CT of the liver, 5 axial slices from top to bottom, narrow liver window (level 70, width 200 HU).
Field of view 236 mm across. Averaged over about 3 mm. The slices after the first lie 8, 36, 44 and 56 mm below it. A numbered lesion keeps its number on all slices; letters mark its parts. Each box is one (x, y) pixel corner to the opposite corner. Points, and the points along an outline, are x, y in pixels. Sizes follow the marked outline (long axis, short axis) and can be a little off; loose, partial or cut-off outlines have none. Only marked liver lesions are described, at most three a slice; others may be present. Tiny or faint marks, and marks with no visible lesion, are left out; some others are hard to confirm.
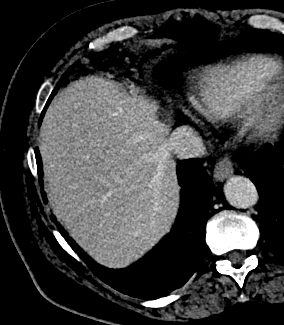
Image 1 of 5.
(1) There is a rounded hypoattenuating focal lesion in the liver, measuring about 14 by 12 mm. It is hypoattenuating to the liver parenchyma by about 70 HU (15 versus 85 HU). Position: (156, 109) to (171, 122).
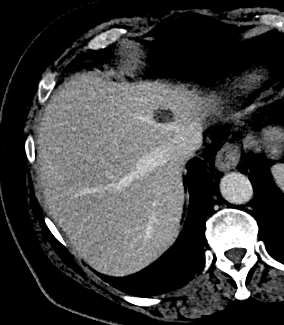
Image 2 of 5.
(1) Hypoattenuating lesion in the liver, about 18 by 13 mm. It measures about 20 HU against about 85 HU in the liver around it. Its margin is well defined. Its bounding box is (153, 108) to (173, 122).
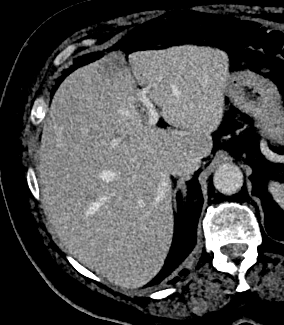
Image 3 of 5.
(2) A hypoattenuating lesion is seen mainly in the right lobe, abutting the liver capsule; it measures about 21 by 18 mm on this slice. Its attenuation is about 55 HU; the adjacent liver is about 75 HU. Location on the image: (102, 54) to (126, 74).
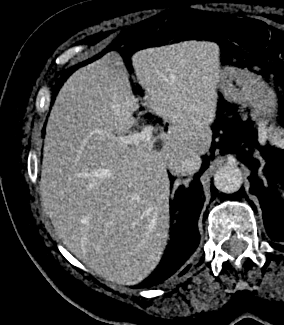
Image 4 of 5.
This slice shows two marked liver lesions. (2) Hypoattenuating lesion in the right hepatic lobe, anteriorly, subcapsular, at (114, 64). (3) Hypoattenuating lesion, 10 by 8 mm, in the liver, within (153, 140) to (163, 150). Lesion 2 is hypoattenuating to the liver parenchyma by about 20 HU (60 versus 80 HU).
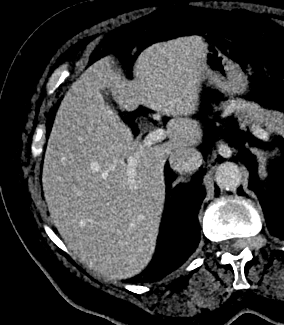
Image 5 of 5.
(2) Hypoattenuating lesion in the right liver lobe, anteriorly, subcapsular. This slice passes near its lower end. Its attenuation is about 35 HU; the adjacent liver is about 75 HU. It lies at (114, 66).
Conclusion: These slices show three marked liver lesions.